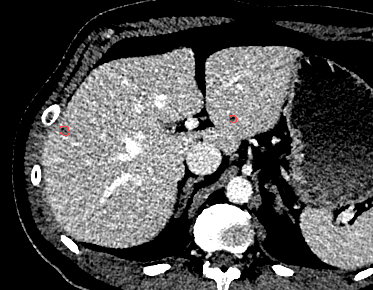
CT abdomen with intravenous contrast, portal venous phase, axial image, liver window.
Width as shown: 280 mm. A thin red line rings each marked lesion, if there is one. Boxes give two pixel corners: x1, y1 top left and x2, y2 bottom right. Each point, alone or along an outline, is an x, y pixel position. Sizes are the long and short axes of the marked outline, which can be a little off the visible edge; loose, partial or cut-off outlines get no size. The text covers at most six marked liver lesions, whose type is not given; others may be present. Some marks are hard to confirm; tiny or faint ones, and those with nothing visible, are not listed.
Two marked liver lesions are seen on this slice. (1) Hypoattenuating lesion, 0.7 cm, in the right lobe, at (64, 130). (2) Hypoattenuating lesion, 0.5 cm, in the left liver lobe, at (232, 118). At this size, both are too small to characterize.